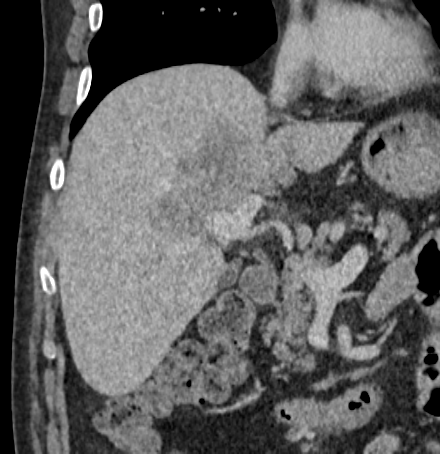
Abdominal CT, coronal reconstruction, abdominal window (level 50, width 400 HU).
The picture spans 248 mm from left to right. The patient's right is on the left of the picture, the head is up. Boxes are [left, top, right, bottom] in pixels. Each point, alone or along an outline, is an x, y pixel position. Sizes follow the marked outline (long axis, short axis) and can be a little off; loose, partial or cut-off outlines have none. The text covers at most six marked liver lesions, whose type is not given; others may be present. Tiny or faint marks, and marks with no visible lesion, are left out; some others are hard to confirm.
There is a large lobulated hypoattenuating mass lesion in the liver. Its attenuation is about 65 HU; the adjacent liver is about 95 HU. Its attenuation is heterogeneous, from about 35 to 95 HU. It may consist of adjoining lesions. Location on the image: (223, 169).